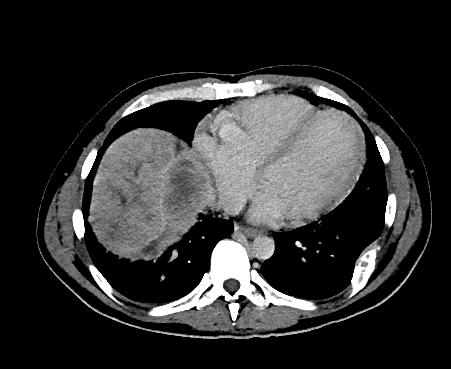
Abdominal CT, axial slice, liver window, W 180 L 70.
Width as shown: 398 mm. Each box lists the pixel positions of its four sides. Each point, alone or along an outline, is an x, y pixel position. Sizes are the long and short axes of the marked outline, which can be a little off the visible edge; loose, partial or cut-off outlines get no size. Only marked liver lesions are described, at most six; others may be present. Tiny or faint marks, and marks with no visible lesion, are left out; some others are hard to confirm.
FINDINGS: There is a heterogeneous lesion mainly in the right lobe, subcapsular, measuring about 112 x 87 mm. It lies within left=90, top=134, right=210, bottom=248.
IMPRESSION: Heterogeneous lesion mainly in the right lobe, 11.2 cm on this slice.